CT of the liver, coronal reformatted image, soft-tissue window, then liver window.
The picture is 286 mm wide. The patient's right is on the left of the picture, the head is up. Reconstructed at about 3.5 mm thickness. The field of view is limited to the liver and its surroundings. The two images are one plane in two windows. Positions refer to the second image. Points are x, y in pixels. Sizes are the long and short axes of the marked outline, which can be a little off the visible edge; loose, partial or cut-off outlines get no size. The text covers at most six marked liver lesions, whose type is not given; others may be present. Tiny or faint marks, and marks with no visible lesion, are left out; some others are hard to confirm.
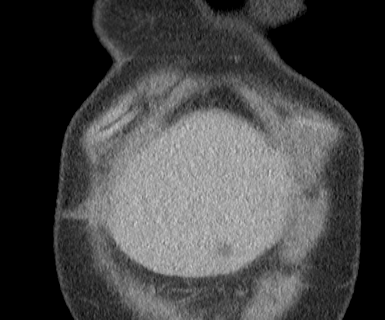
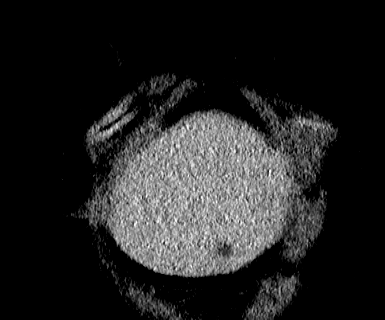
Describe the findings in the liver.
Rounded hypoattenuating focal lesion in the liver, about 1.4 x 1.2 cm.
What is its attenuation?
Its attenuation is about 45 HU; the adjacent liver is about 90 HU.
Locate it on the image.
Location on the image: (223, 249).